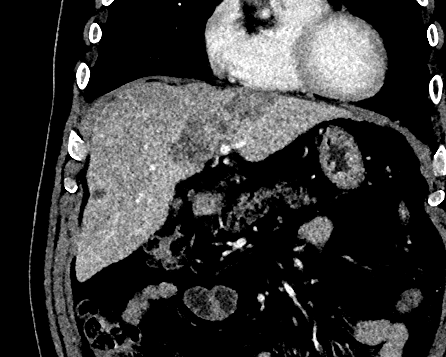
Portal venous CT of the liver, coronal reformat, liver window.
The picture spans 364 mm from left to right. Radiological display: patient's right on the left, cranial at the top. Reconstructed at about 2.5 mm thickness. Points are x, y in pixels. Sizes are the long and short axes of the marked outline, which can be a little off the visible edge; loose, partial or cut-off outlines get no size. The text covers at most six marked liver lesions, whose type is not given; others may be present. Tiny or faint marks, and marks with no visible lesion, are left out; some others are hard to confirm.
FINDINGS: This plane shows two marked liver lesions. (1) Hypoattenuating lesion, 95 by 36 mm overall, mostly in the left hepatic lobe, at (200, 139). (2) Rounded hypoattenuating lesion, 11 by 9 mm, in the right hepatic lobe, at (98, 193). Lesion 1 is hypoattenuating to the liver parenchyma by about 25 HU (65 versus 90 HU). Its outline is notched, as when neighboring lesions touch.
Impression: Two liver lesions in both lobes, the largest 9.5 cm on this plane.